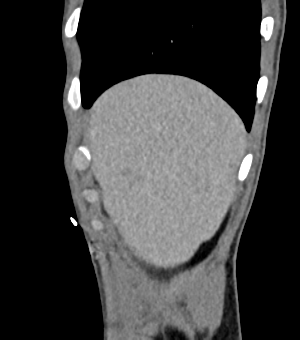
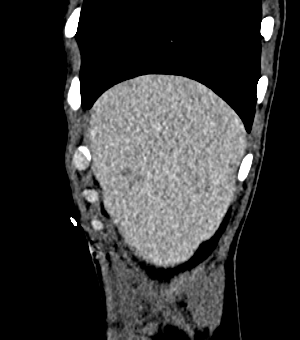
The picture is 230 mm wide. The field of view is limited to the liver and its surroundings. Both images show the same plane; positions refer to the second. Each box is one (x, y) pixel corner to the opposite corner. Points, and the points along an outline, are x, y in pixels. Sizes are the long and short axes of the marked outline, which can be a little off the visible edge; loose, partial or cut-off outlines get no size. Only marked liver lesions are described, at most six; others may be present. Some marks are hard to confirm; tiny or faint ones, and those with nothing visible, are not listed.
Abdominal CT, sagittal reformat, soft-tissue window, then liver window.
- Findings: This plane shows a hypoattenuating lesion in the right hepatic lobe.
- Appearance: Its attenuation is about 80 HU; the adjacent liver is about 100 HU.
- Position: It lies at (132, 176).
- Impression: Hypoattenuating lesion in the right hepatic lobe.